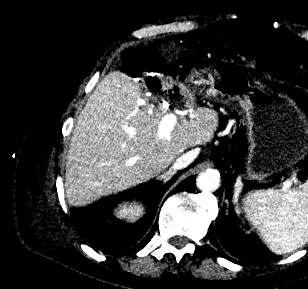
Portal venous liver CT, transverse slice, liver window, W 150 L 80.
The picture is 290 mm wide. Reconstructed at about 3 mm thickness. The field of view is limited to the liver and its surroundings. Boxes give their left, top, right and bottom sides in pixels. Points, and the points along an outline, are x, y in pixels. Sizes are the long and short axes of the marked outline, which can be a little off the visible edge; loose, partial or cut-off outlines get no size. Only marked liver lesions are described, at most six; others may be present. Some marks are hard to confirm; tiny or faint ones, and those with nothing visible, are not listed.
- Findings: No liver lesion is outlined on this slice. Liver attenuation is about 105 HU.